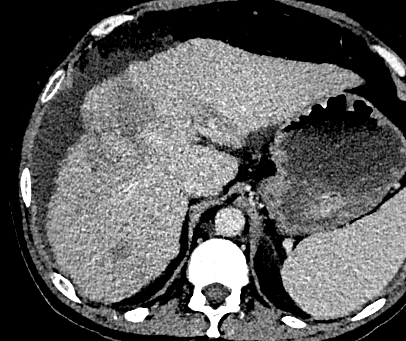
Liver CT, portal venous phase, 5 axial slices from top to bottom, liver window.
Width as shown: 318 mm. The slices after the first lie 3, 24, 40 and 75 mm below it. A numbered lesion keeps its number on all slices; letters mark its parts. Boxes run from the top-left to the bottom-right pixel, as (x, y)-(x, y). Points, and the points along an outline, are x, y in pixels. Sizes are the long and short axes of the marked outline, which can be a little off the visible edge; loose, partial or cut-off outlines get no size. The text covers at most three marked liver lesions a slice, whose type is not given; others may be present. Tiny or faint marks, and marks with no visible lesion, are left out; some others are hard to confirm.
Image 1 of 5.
At least two marked liver lesions are seen on this slice. (1) Large faintly hypoattenuating lesion in the liver, at (120, 112). (2) Hypoattenuating focal lesion, 2.0 x 1.5 cm, in the right lobe, posteriorly, within (109, 241)-(131, 262). Lesion 1 is hypoattenuating to the liver parenchyma by about 15 HU (55 versus 70 HU).
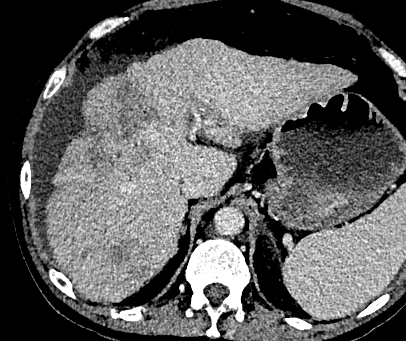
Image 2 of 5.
Three focal liver lesions are marked on this slice. (1) Large mildly hypoattenuating lesion, in the liver, at (120, 110). (2) 2.1 x 1.7 cm slightly hypoattenuating focal lesion in the right liver lobe, posteriorly, within (108, 241)-(132, 263). (3) Slightly hypoattenuating focal lesion, in the left lobe, at (214, 116). Lesion 1 is hypoattenuating to the liver parenchyma by about 15 HU (55 versus 70 HU).
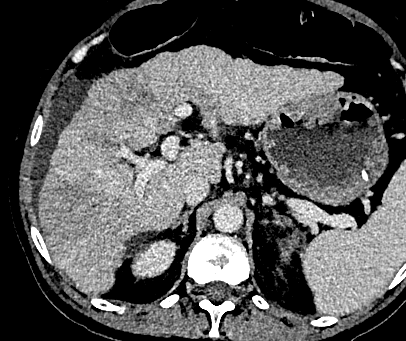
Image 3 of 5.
There are three marked areas on this slice; they are parts of two liver lesions. (1a) Part with heterogeneous enhancement in the liver, at (136, 101). (4) Lobulated mildly hypoattenuating mass lesion in the right lobe, at (73, 196). (1b) Mildly hypoattenuating part, in the right hepatic lobe, at (101, 136). Part 1a may consist of adjoining lesions.
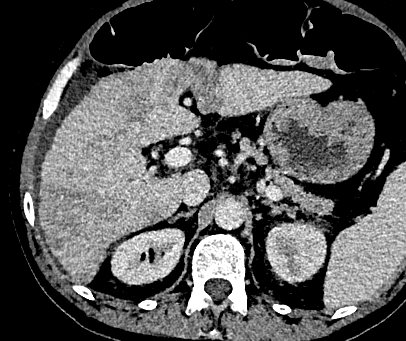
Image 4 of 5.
(5) A hypoattenuating lesion is seen in the left lobe, subcapsular. Its attenuation is about 55 HU; the adjacent liver is about 75 HU. Its outline is notched, as when neighboring lesions touch. Position: (203, 83).
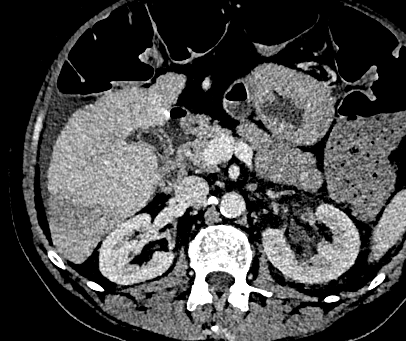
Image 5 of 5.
(6) Faintly hypoattenuating lesion in the right hepatic lobe. It is hypoattenuating to the liver parenchyma by about 10 HU (55 versus 65 HU). It lies at (69, 213).
Conclusion: Six marked liver lesions are seen on these slices in both lobes.